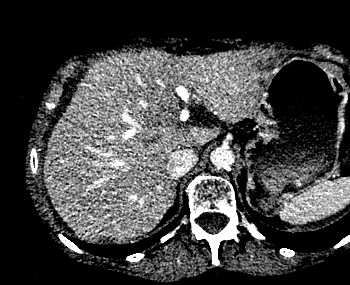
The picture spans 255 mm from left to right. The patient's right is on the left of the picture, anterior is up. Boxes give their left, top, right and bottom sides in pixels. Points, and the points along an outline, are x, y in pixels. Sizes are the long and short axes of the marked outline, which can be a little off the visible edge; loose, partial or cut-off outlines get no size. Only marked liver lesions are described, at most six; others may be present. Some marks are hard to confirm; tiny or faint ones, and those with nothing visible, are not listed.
Abdominal CT with intravenous contrast, portal venous phase, axial slice, liver window, W 160 L 110.
This slice shows three marked areas, which belong to two liver lesions. (1a) 1.7 x 1.1 cm oval hypoattenuating part in the left lobe, outline (271, 57) (274, 58) (278, 63) (273, 70) (270, 72) (260, 72) (256, 69) (255, 63) (258, 60) (264, 60). (1b) 0.5 cm hypoattenuating part in the left lobe, within left=259, top=80, right=265, bottom=85. (2) Hypoattenuating focal lesion in the right hepatic lobe, at (154, 140). Part 1a is hypoattenuating to the liver parenchyma by about 30 HU (75 versus 105 HU).